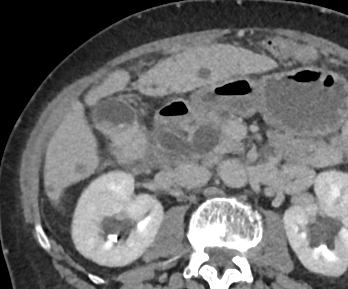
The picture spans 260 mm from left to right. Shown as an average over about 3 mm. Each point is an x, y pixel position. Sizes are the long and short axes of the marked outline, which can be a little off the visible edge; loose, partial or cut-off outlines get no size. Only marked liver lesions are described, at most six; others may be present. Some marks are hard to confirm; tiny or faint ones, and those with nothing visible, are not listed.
CT of the liver, portal venous phase, transverse slice, abdominal window (level 50, width 400 HU).
Three marked liver lesions are seen on this slice. (1) 10 by 9 mm hypoattenuating focal lesion in the left hepatic lobe, at (204, 73). (2) 7 mm hypoattenuating lesion in the right hepatic lobe, abutting the liver capsule, at (51, 188). (3) Hypoattenuating lesion in the right lobe, at (80, 168). It is larger on the slices below. Lesion 2 is too small to characterize. Lesion 1's attenuation is about 30 HU; the adjacent liver is about 95 HU. It is well defined.